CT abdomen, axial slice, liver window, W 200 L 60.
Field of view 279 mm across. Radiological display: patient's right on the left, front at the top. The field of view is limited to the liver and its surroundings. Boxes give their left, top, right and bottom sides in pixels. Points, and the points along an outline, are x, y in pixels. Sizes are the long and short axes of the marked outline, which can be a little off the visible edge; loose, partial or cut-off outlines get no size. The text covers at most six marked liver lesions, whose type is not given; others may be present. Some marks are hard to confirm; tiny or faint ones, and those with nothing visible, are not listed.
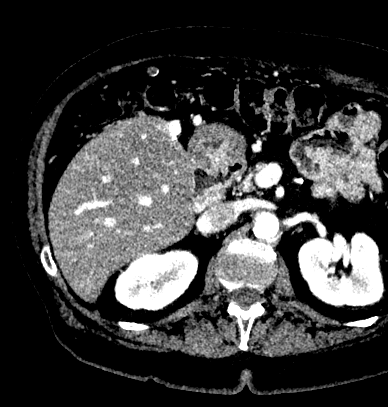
On this image: A markedly hyperattenuating focal lesion is seen in the liver. This slice passes near its lower end. It contains markedly hyperattenuating material (over 300 HU) at (175, 123). Position: (176, 128).
Summary: Markedly hyperattenuating focal lesion in the liver on this slice.